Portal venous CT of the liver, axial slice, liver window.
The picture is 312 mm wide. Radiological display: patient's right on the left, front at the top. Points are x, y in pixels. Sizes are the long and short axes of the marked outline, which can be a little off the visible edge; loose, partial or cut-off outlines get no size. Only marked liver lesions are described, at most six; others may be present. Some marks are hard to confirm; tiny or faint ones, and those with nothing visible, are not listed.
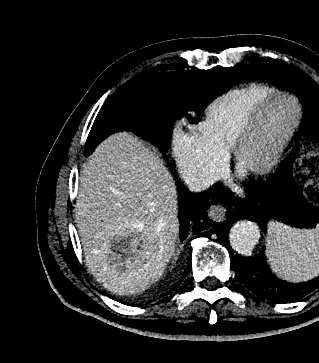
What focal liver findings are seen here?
There is a hypoattenuating mass in the right hepatic lobe, toward the back. This slice passes near its upper end.
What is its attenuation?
It measures about 75 HU against about 105 HU in the liver around it.
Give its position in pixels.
It lies at (126, 250).